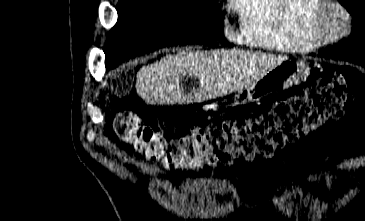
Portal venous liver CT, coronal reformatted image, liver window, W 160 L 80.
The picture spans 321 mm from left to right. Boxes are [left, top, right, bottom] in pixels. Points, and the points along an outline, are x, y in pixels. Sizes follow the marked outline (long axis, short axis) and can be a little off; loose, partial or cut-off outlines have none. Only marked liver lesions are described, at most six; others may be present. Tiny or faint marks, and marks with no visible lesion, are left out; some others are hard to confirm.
On this image: This plane shows a round poorly enhancing, hypoattenuating lesion mostly in the left hepatic lobe, about 2.0 x 1.9 cm. It measures about 35 HU against about 90 HU in the liver around it. Its bounding box is [179, 74, 200, 96].
Conclusion: Round poorly enhancing, hypoattenuating lesion mostly in the left hepatic lobe, up to 2.0 cm here.